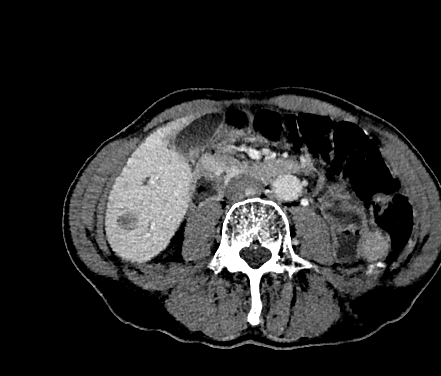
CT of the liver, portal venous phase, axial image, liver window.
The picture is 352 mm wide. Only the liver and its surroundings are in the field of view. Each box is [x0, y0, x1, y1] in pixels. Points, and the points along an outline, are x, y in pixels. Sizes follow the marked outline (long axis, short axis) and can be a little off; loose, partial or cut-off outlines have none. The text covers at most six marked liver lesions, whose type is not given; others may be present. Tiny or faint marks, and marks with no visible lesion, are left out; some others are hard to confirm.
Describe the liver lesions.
This slice shows a round hypoattenuating lesion in the right lobe, about 17 x 15 mm.
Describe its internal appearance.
Its attenuation is about 65 HU; the adjacent liver is about 105 HU.
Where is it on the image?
Position: [117, 212, 137, 230].